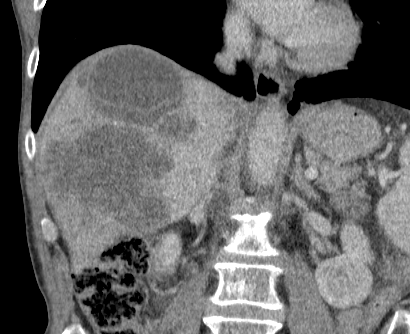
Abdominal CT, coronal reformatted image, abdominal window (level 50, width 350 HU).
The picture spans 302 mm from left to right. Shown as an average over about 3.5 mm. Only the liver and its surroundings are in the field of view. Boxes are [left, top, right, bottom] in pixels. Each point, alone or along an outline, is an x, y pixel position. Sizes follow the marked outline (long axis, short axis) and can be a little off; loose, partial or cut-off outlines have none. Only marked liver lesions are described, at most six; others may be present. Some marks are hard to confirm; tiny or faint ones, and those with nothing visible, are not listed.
{"findings": "There is a large hypoattenuating mass in the right hepatic lobe.", "appearance": "Its attenuation is about 30 HU; the adjacent liver is about 80 HU. It may consist of adjoining lesions.", "position": "(111, 169).", "impression": "Large hypoattenuating mass in the right hepatic lobe."}